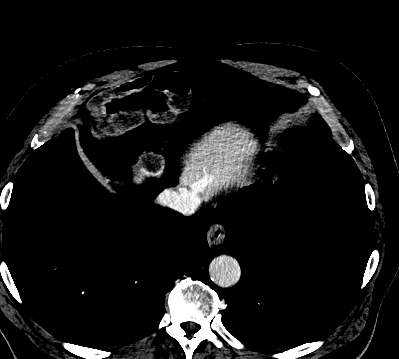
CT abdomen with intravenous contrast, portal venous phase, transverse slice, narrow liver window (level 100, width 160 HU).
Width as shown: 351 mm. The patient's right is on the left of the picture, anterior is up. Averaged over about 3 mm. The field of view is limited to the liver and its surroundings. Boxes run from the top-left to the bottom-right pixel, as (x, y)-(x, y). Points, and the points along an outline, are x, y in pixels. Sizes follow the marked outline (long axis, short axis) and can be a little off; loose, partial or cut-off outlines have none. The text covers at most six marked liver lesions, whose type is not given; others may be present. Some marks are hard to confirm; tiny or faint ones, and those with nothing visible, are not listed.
A poorly enhancing, hypoattenuating focal lesion is seen in the liver. It is larger on the slices below. It is hypoattenuating to the liver parenchyma by about 90 HU (35 versus 125 HU). It lies at (151, 163).